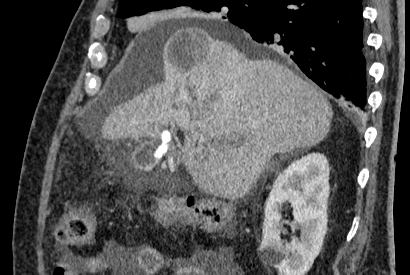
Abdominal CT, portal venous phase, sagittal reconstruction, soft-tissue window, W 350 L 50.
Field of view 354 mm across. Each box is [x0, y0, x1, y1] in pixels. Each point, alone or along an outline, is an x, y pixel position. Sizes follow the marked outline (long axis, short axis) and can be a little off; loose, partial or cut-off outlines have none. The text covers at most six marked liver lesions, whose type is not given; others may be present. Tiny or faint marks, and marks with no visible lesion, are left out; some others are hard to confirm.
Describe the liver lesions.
This plane shows at least three marked liver lesions. (1) Round hypoattenuating, poorly enhancing lesion, 4.0 x 3.4 cm, in the liver, outline 192,28 200,30 206,36 208,41 207,53 205,59 202,62 198,63 191,69 181,72 172,65 168,59 167,56 168,45 171,38 178,31. (2) Lobulated hypoattenuating mass lesion in the right lobe, at (234, 140). (3) Hypoattenuating, poorly enhancing lesion, 1.0 x 0.8 cm, in the right hepatic lobe, outline 215,91 218,93 219,97 216,100 212,101 210,100 210,96.
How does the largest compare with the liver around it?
Lesion 1 is hypoattenuating to the liver parenchyma by about 60 HU (35 versus 95 HU).